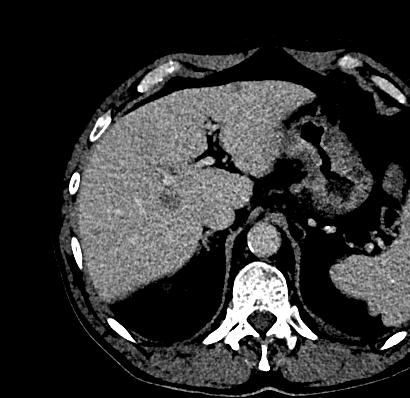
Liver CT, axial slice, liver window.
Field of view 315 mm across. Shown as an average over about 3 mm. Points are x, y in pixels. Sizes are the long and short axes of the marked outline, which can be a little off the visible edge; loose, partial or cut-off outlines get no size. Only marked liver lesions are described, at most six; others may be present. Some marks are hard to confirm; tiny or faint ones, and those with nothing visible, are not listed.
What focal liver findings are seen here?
Two focal liver lesions are marked on this slice. (1) 17 by 14 mm hypoattenuating lesion in the right lobe, at (168, 199). (2) Hypoattenuating focal lesion in the left liver lobe, at (237, 87).
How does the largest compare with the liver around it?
Lesion 1 is hypoattenuating to the liver parenchyma by about 25 HU (60 versus 85 HU).